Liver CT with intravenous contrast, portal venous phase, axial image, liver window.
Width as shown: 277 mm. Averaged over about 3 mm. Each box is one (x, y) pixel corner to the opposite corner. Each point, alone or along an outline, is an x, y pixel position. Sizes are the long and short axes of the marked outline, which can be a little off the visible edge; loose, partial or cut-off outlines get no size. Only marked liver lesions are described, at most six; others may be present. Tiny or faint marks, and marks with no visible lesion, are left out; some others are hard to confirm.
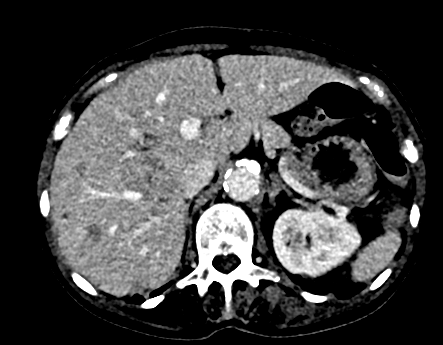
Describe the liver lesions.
Hypoattenuating lesion in the right liver lobe, posteriorly, about 9 mm.
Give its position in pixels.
Location on the image: (87, 226) to (99, 239).